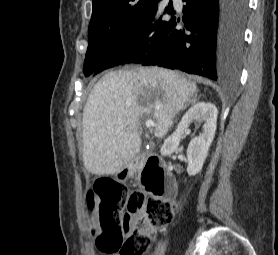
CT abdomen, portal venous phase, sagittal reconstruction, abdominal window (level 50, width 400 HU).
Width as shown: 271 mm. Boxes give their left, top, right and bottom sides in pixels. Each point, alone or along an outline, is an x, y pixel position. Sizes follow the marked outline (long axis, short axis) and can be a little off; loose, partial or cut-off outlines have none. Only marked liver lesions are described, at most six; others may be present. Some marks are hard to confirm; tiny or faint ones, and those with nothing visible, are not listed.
- Findings: There is an oval poorly enhancing, hypoattenuating mass in the right hepatic lobe, measuring about 31 by 22 mm.
- Appearance: Its attenuation is about 50 HU; the adjacent liver is about 105 HU.
- Position: left=136, top=84, right=165, bottom=107.
- Impression: Oval poorly enhancing, hypoattenuating mass, 3.1 cm, in the right hepatic lobe.